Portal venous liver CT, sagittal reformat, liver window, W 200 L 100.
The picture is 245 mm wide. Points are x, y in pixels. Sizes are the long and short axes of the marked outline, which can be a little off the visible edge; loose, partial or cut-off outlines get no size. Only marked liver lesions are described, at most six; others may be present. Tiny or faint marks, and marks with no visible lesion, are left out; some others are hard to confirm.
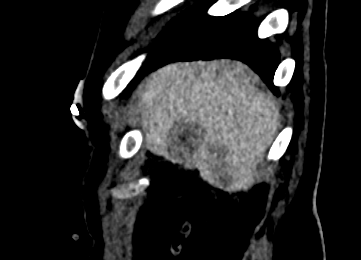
- Findings: This plane shows a lobulated hypoattenuating mass lesion in the right hepatic lobe, about 61 by 31 mm overall.
- Appearance: It measures about 80 HU against about 115 HU in the liver around it. It enhances unevenly, from about 55 to 110 HU. It may consist of adjoining lesions.
- Impression: Lobulated hypoattenuating mass lesion in the right hepatic lobe, 6.1 cm on this plane.